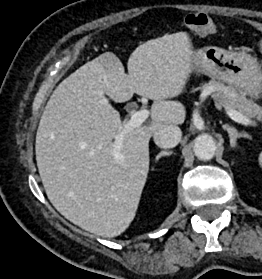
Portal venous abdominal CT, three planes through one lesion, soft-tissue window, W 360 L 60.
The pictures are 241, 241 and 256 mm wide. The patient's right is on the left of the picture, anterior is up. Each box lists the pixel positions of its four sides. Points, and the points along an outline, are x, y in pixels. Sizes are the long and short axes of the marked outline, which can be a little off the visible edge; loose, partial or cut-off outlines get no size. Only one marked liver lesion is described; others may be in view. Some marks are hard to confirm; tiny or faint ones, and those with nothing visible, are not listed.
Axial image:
Rounded hypoattenuating lesion in the right liver lobe, toward the front, abutting the liver capsule, about 1.5 x 1.5 cm. It measures about 80 HU against about 110 HU in the liver around it. Its outline runs through (106, 54) (112, 55) (116, 60) (114, 66) (110, 69) (105, 69) (100, 62) (101, 57).
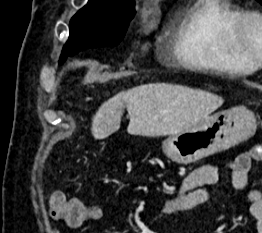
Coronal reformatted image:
1.6 x 1.4 cm. Its outline runs through (104, 119) (111, 119) (116, 123) (115, 128) (109, 133) (103, 132) (100, 128) (100, 123).
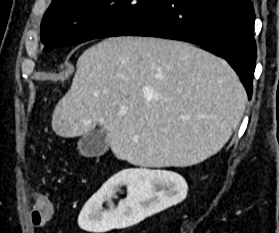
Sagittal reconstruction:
1.6 x 1.4 cm. Its outline runs through (56, 118) (63, 119) (69, 124) (69, 129) (66, 132) (60, 133) (55, 130) (54, 122).
Conclusion: The lesion has a longest axial diameter of 16 mm over all slices, spans 16 mm from top to bottom and holds about 1.6 mL.